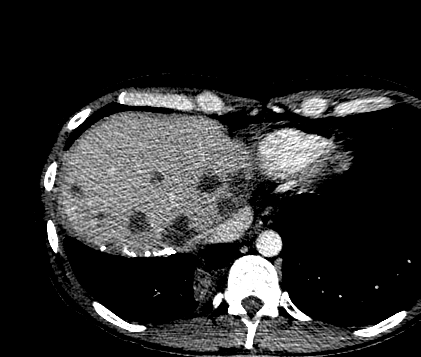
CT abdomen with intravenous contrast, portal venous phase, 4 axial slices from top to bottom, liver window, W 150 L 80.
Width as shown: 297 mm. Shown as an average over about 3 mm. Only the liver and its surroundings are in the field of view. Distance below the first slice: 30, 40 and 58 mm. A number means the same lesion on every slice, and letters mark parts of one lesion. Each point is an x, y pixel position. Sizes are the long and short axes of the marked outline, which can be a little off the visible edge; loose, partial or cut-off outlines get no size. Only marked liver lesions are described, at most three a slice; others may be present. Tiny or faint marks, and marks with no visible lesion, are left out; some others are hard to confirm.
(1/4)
This slice shows seven marked areas, which belong to six liver lesions. (1) Hypoattenuating lesion, 2.5 x 2.1 cm, in the liver, at (178, 232). (2a) Lobulated poorly enhancing, hypoattenuating part, in the liver, at (227, 205). (3) Poorly enhancing, hypoattenuating lesion, in the liver, at (138, 223). This slice passes near its upper end. Lesion 1's attenuation is about 30 HU; the adjacent liver is about 80 HU.
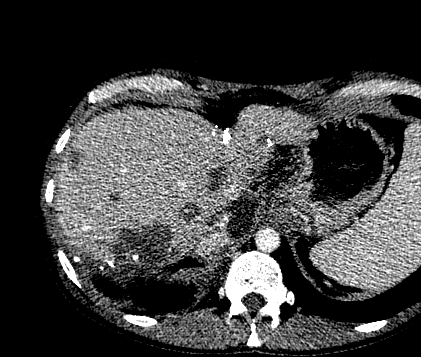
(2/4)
This slice shows five marked liver lesions. (3) Oval hypoattenuating, poorly enhancing mass, 4.4 x 2.9 cm, in the liver, at (149, 244). (2) 1.9 x 1.5 cm hypoattenuating, poorly enhancing lesion in the liver, at (218, 178). (4) Round hypoattenuating, poorly enhancing lesion, 1.4 x 1.3 cm, in the liver, at (190, 211). Lesion 3 is hypoattenuating to the liver parenchyma by about 45 HU (40 versus 85 HU).
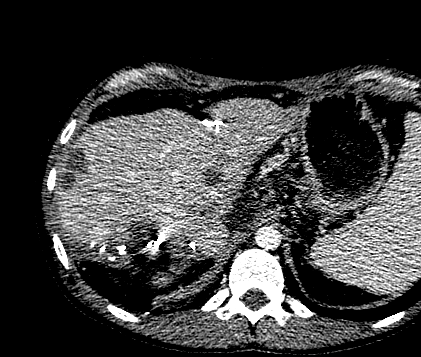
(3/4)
At least three marked liver lesions are seen on this slice. (5) Poorly enhancing, hypoattenuating mass lesion, 3.0 x 1.7 cm, in the liver, at (76, 163). (3) Hypoattenuating lesion in the liver, at (138, 232). It is larger on the slices above. (2) Round hypoattenuating, poorly enhancing lesion, in the liver, at (213, 178). This slice passes near its lower end. Lesion 5 is hypoattenuating to the liver parenchyma by about 40 HU (50 versus 90 HU).
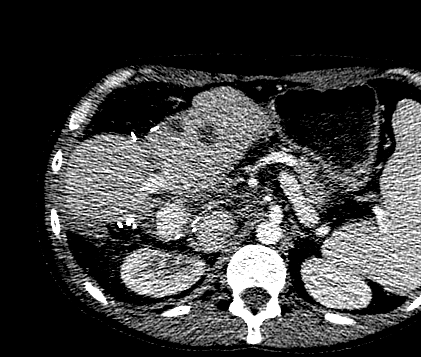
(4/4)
This slice shows two marked liver lesions. (6) 1.4 x 1.3 cm round hypoattenuating, poorly enhancing focal lesion in the liver, at (207, 134). (7) 1.3 x 1.1 cm rounded hypoattenuating focal lesion in the liver, at (174, 124). Lesion 6's attenuation is about 50 HU; the adjacent liver is about 90 HU.
Impression: More than 15 liver lesions are marked in the scan.